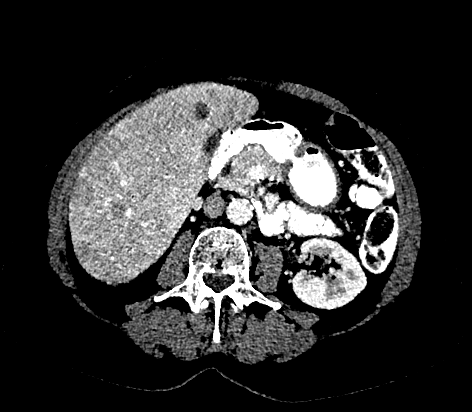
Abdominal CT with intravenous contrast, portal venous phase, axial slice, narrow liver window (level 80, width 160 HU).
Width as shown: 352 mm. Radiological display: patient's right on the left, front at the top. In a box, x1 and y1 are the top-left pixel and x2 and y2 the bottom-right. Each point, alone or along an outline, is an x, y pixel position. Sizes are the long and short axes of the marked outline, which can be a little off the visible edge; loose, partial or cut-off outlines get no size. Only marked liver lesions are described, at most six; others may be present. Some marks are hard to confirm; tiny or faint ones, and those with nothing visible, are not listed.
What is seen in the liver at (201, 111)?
Rounded hypoattenuating, poorly enhancing lesion in the left lobe, about 1.3 x 1.1 cm. It measures about 45 HU against about 100 HU in the liver around it. Its margin is well defined.
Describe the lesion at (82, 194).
Slightly hypoattenuating lesion in the right hepatic lobe. It is hypoattenuating to the liver parenchyma by about 10 HU (90 versus 100 HU).
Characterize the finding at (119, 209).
Round hypoattenuating focal lesion in the right lobe, about 1.3 x 1.2 cm. Its attenuation is about 80 HU; the adjacent liver is about 105 HU.